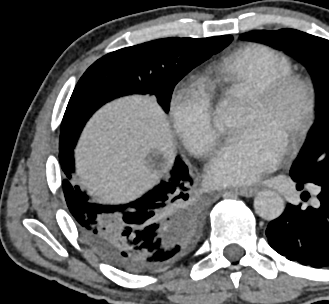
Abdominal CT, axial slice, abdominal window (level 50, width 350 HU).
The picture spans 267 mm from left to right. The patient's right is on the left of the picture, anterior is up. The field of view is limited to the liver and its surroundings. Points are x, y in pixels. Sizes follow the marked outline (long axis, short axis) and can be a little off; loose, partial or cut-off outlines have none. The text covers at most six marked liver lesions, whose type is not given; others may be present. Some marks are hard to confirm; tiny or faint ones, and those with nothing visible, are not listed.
On this image: A rounded hypoattenuating lesion is seen in the right lobe; it measures about 1.8 x 1.7 cm on this slice. It measures about 35 HU against about 90 HU in the liver around it.
Summary: Rounded hypoattenuating lesion in the right lobe, up to 1.8 cm here.